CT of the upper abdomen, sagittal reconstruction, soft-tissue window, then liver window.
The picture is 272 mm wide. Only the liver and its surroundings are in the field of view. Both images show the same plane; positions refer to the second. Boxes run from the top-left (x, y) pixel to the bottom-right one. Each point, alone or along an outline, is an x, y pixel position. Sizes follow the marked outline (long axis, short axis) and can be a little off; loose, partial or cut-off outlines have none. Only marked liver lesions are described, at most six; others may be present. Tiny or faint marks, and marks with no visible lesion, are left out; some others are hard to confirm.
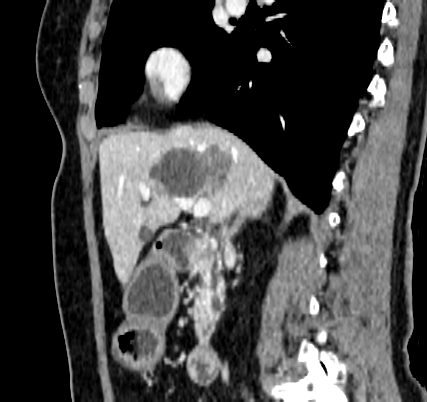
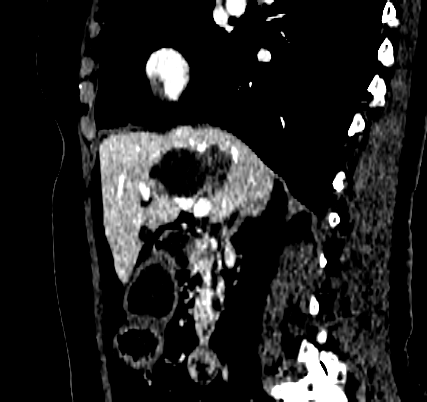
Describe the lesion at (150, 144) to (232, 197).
Hypoattenuating mass in the liver, about 53 by 32 mm. It measures about 25 HU against about 135 HU in the liver around it. Its attenuation is heterogeneous, from about 0 to 70 HU. It is well circumscribed.
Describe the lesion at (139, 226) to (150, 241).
Hypoattenuating lesion in the liver, abutting the liver capsule, about 10 by 8 mm. It is hypoattenuating to the liver parenchyma by about 105 HU (25 versus 130 HU). Its margin is well defined.